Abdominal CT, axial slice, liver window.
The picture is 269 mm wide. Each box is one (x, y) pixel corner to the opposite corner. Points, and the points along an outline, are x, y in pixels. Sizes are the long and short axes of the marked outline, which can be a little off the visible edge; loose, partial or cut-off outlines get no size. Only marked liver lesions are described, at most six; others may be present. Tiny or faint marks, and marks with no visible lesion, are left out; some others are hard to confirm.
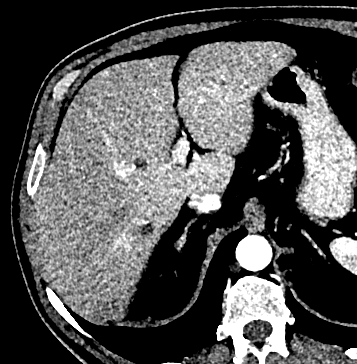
Oval hypoattenuating focal lesion in the right lobe, about 12 x 9 mm. It is hypoattenuating to the liver parenchyma by about 65 HU (15 versus 80 HU). It is well circumscribed. Its edge follows 148,223 152,225 152,232 146,235 141,234 139,232 140,227.